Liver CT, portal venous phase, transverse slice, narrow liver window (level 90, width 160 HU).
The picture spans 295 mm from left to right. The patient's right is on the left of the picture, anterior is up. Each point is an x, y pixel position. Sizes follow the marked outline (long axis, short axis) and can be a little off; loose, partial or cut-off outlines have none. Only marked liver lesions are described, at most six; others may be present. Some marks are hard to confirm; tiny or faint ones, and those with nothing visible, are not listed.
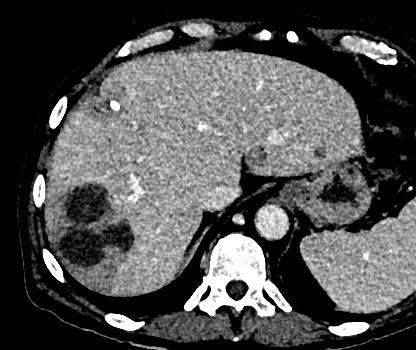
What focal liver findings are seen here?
This slice shows four marked liver lesions. (1) 61 x 56 mm hypoattenuating mass lesion in the right lobe, at (89, 236). (2) Hypoattenuating lesion, 16 x 14 mm, in the liver, at (257, 156). (3) Hypoattenuating lesion in the right hepatic lobe, toward the front, at (100, 110). It is larger on the slices below. (4) 10 x 9 mm rounded hypoattenuating focal lesion in the left hepatic lobe, at (320, 152).
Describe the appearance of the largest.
Lesion 1 is hypoattenuating to the liver parenchyma by about 70 HU (30 versus 100 HU). It is partially enhancing, ranging from about 15 to 80 HU.